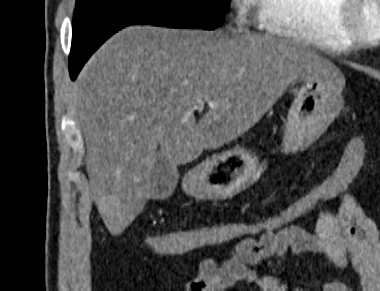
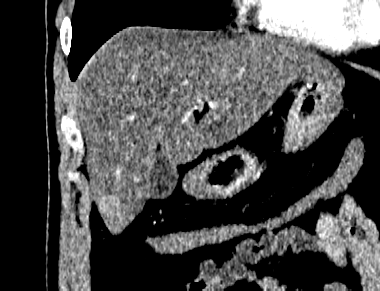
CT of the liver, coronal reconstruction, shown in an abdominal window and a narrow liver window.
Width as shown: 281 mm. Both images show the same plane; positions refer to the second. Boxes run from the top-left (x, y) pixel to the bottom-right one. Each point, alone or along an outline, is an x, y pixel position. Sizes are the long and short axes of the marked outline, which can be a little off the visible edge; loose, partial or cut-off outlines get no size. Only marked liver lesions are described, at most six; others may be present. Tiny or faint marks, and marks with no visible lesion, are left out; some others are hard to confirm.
{"findings": "This plane shows a focal lesion in the right liver lobe.", "position": "It lies at (105, 202).", "impression": "Focal lesion in the right liver lobe on this plane."}